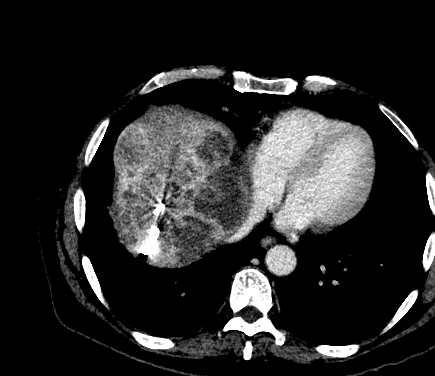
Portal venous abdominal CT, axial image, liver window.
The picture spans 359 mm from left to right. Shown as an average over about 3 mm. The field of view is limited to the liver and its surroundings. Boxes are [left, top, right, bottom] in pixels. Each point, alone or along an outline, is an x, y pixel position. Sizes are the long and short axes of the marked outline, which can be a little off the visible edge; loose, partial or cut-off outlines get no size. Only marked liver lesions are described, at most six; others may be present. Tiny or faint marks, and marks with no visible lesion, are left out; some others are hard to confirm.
This slice shows two marked areas that join into one lesion outside it. (1a) Large heterogeneous part in the liver, subcapsular, at (167, 217). (1b) Oval hypoattenuating part, 29 x 22 mm, mainly in the right lobe, within [118, 130, 144, 165]. Part 1a is heterogeneous, ranging from about 35 to 185 HU. It contains markedly hyperattenuating material (over 1000 HU) at (150, 247).